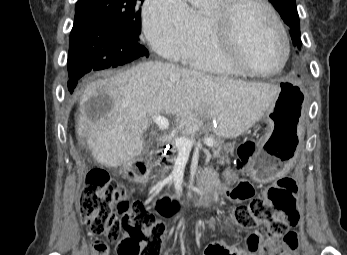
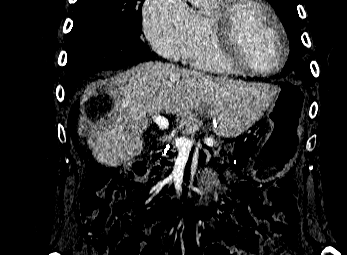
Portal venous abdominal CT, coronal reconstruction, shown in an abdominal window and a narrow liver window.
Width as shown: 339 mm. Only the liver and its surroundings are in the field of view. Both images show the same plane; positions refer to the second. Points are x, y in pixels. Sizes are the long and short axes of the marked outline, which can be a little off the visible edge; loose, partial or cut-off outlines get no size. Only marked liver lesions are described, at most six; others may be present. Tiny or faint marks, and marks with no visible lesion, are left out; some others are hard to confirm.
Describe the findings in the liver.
An oval poorly enhancing, hypoattenuating mass lesion is seen in the right lobe; it measures about 36 by 27 mm on this plane.
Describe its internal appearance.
It measures about 35 HU against about 100 HU in the liver around it.